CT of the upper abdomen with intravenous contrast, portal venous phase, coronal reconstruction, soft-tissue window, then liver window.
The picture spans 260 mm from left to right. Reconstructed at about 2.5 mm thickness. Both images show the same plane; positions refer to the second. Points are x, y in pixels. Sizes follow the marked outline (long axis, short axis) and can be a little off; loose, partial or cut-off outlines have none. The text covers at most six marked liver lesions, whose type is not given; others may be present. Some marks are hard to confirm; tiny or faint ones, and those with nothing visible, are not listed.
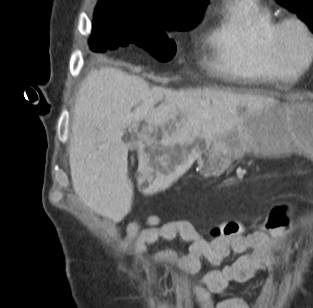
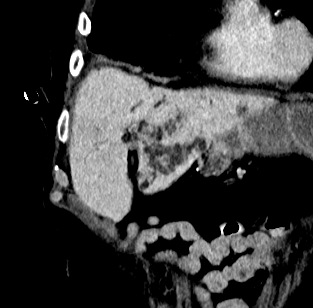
FINDINGS: Hypoattenuating mass in the liver. It is hypoattenuating to the liver parenchyma by about 50 HU (45 versus 95 HU). It enhances only in part, measuring from about 20 to 80 HU. It may consist of adjoining lesions. Location on the image: (160, 155).
IMPRESSION: Hypoattenuating mass in the liver on this plane.